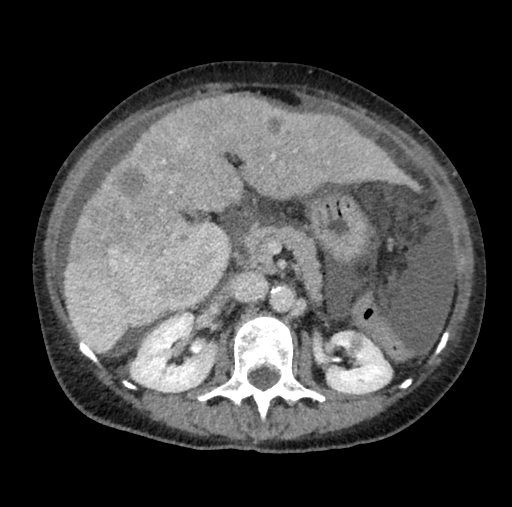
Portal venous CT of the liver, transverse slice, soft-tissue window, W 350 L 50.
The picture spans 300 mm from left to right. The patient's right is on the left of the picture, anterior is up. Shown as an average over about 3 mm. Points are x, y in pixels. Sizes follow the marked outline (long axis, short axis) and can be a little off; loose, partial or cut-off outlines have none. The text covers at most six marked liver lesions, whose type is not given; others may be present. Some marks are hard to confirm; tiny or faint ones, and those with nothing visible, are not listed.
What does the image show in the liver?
This slice shows three marked liver lesions. (1) Round poorly enhancing, hypoattenuating lesion in the right liver lobe, at (131, 182). This slice passes near its upper end. (2) Hypoattenuating lesion in the right liver lobe, at (177, 288). This slice passes near its lower end. (3) Hypoattenuating lesion, in the left hepatic lobe, at (275, 124). It is larger on the slices below.
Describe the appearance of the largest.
Lesion 1 is hypoattenuating to the liver parenchyma by about 40 HU (55 versus 95 HU).